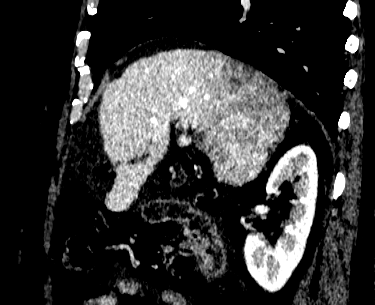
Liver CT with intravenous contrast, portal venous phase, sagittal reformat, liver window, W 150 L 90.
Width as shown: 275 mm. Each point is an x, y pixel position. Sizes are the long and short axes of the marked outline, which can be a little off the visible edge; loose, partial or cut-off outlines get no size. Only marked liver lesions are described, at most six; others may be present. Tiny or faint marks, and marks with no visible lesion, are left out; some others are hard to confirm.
- Findings: This plane shows two marked areas that join into one lesion outside it. (1a) Hypoattenuating part, in the right hepatic lobe, abutting the liver capsule, at (236, 81). (1b) Hypoattenuating part, in the right hepatic lobe, at (220, 154).
- Appearance: Part 1a's attenuation is about 95 HU; the adjacent liver is about 115 HU. It may consist of adjoining lesions.